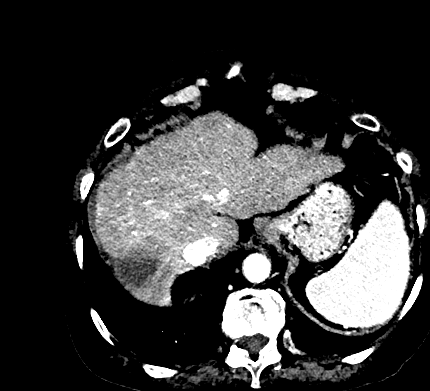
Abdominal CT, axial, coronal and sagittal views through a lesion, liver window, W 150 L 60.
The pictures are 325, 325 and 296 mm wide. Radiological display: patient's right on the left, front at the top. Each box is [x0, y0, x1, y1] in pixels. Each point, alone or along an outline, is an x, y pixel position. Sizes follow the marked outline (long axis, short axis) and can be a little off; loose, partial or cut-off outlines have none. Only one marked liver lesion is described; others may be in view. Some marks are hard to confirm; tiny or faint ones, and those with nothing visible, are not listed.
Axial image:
Hypoattenuating lesion in the right lobe. It is hypoattenuating to the liver parenchyma by about 40 HU (25 versus 65 HU). It lies at (135, 270).
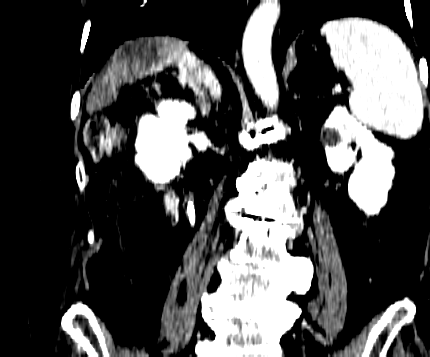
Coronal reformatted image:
Position: (143, 54).
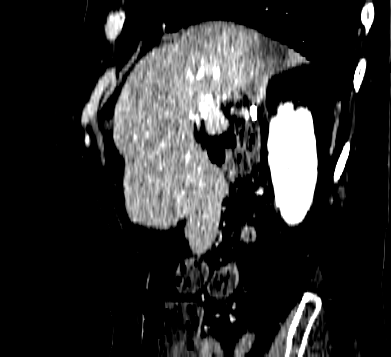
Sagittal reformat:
Position: (272, 55).
Summary: Hypoattenuating lesion in the right lobe.